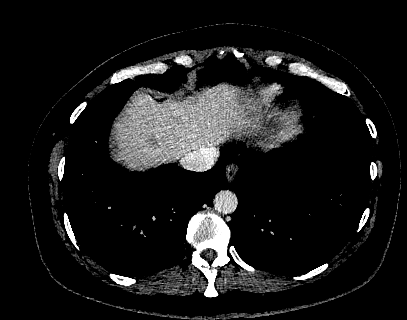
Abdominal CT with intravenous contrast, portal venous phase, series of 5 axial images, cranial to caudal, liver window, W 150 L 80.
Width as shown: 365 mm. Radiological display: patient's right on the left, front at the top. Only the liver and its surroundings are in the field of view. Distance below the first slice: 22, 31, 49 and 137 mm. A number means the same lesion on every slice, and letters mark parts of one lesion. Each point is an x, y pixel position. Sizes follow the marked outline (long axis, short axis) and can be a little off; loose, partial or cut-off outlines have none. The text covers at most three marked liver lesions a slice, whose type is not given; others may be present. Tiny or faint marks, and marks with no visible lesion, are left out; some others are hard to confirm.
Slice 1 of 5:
(1) Hypoattenuating lesion in the liver, about 9 by 7 mm. It lies at (153, 141).
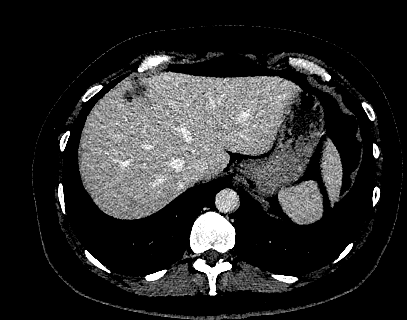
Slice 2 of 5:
(2) There is a hypoattenuating, poorly enhancing focal lesion in the liver, measuring about 23 by 18 mm. It measures about 50 HU against about 90 HU in the liver around it.
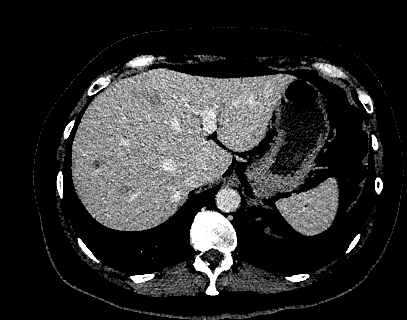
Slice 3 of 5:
(3) This slice shows a hypoattenuating lesion in the right lobe, about 9 mm. At this size it is too small to characterize. It lies at (97, 163).
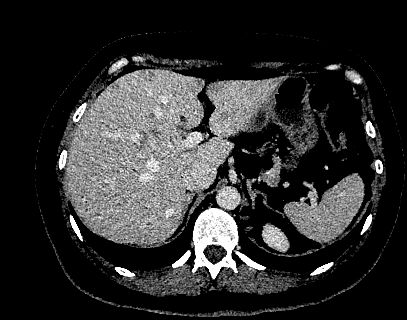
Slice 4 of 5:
This slice shows at least two marked liver lesions. (4) 6 mm hypoattenuating lesion in the liver, at (154, 132). (5) 6 mm hypoattenuating lesion in the left liver lobe, at (182, 118). At this size, lesion 5 is too small to characterize.
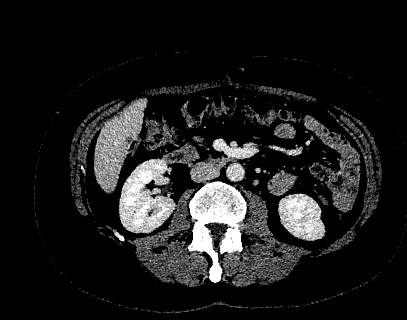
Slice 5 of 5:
(6) Hypoattenuating lesion in the right liver lobe, about 6 mm. At this size it is too small to characterize. It lies at (128, 139).
IMPRESSION: Six marked liver lesions are seen on these slices in both lobes. The largest has a longest axial diameter of 23 mm over all slices, spans 18 mm from top to bottom and holds about 3.4 mL.